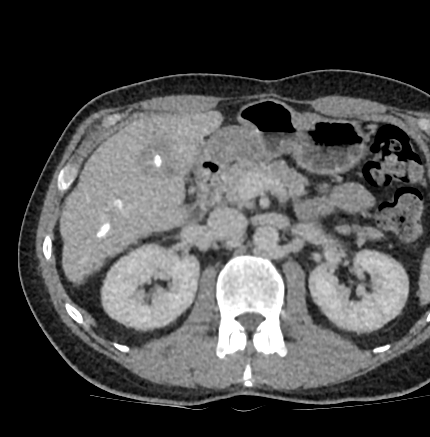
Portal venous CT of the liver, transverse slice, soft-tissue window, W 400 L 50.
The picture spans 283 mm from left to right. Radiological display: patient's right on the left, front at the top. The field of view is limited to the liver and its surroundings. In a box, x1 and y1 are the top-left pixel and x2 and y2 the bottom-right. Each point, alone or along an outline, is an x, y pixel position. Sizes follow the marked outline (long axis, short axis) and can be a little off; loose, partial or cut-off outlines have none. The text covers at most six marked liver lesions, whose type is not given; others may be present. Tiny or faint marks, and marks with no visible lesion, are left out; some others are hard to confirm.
Description: A heterogeneous mass lesion is seen in the liver; it measures about 30 by 28 mm on this slice. Its attenuation is heterogeneous, from about 50 to 200 HU. Outline: 155,136 165,137 170,142 171,150 179,168 178,174 171,178 145,174 137,163 138,152 151,138.
Summary: Heterogeneous mass lesion, 3.0 cm, in the liver.